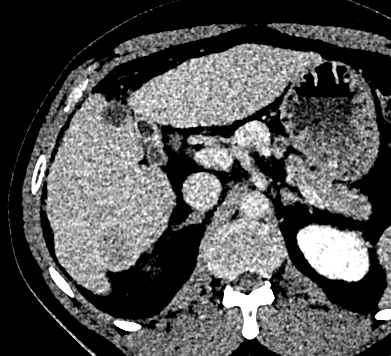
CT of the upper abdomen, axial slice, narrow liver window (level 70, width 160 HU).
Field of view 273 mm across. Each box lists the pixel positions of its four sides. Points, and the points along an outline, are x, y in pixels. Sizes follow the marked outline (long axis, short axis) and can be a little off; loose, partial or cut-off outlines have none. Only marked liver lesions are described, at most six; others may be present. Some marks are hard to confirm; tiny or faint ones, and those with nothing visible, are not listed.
FINDINGS: Two focal liver lesions are marked on this slice. (1) Heterogeneous lesion, 30 by 29 mm, in the right hepatic lobe, toward the back, within left=96, top=226, right=134, bottom=266. (2) 19 by 18 mm hypoattenuating focal lesion in the right lobe, anteriorly, subcapsular, within left=101, top=102, right=127, bottom=126.
IMPRESSION: Two liver lesions in the right lobe, the largest 3.0 cm on this slice.